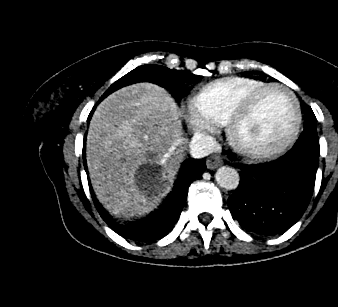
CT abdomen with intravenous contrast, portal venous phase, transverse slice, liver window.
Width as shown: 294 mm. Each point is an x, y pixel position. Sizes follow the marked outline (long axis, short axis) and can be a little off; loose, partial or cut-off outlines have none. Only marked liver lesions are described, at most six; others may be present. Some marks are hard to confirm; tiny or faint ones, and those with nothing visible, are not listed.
{"findings": "This slice shows a round poorly enhancing, hypoattenuating lesion mainly in the right lobe, about 3.2 x 3.1 cm.", "appearance": "It is hypoattenuating to the liver parenchyma by about 45 HU (35 versus 80 HU).", "impression": "Round poorly enhancing, hypoattenuating lesion mainly in the right lobe, up to 3.2 cm here."}